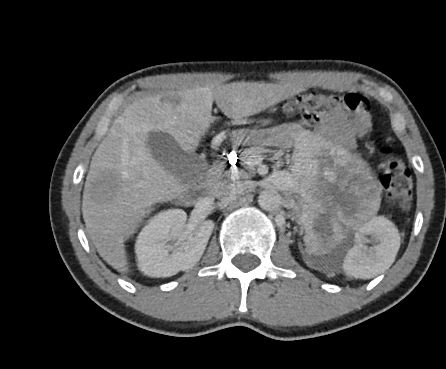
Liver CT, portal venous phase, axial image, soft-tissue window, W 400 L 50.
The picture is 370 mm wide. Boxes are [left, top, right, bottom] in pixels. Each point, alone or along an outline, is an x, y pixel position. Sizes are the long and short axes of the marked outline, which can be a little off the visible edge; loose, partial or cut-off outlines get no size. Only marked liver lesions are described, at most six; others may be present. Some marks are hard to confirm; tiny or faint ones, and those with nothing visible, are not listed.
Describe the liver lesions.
Two marked liver lesions are seen on this slice. (1) Hypoattenuating lesion, 3.2 x 2.8 cm, in the right lobe, within [87, 168, 120, 204]. (2) 1.7 x 1.1 cm ovoid hypoattenuating, poorly enhancing lesion in the liver, within [161, 94, 180, 106].
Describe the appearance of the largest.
Lesion 1 measures about 60 HU against about 85 HU in the liver around it.